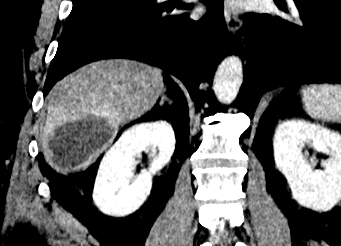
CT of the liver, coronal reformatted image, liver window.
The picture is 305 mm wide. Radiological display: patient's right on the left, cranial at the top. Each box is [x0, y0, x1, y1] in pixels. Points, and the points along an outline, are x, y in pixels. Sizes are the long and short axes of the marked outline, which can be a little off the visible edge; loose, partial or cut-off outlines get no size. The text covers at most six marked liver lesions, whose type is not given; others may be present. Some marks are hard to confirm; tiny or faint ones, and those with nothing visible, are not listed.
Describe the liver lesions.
A hypoattenuating lesion is seen in the right liver lobe, subcapsular; it measures about 6.3 x 4.4 cm on this plane.
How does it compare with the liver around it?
It is hypoattenuating to the liver parenchyma by about 55 HU (20 versus 75 HU).
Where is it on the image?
Its bounding box is [47, 114, 113, 171].